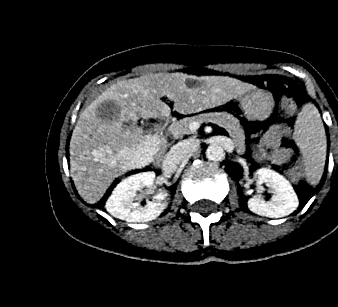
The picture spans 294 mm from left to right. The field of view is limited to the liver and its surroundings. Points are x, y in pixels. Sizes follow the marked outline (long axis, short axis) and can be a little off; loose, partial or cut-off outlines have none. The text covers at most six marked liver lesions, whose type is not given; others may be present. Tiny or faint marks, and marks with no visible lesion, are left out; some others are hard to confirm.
Liver CT, portal venous phase, axial slice, narrow liver window (level 80, width 200 HU).
FINDINGS: There are at least four marked areas on this slice; they are parts of at least three liver lesions. (1) Hyperattenuating lesion in the right liver lobe, subcapsular, at (145, 149). This slice passes near its lower end. (2a) Poorly enhancing, hypoattenuating part, 2.1 x 2.0 cm, in the right liver lobe, anteriorly, at (107, 111). (3) Oval hypoattenuating focal lesion, 1.4 x 1.0 cm, in the left lobe, at (191, 83). (2b) Hypoattenuating, poorly enhancing part, in the right lobe, at (128, 124). Lesion 1 is hyperattenuating to the liver parenchyma by about 40 HU (135 versus 95 HU).
Impression: Multiple liver lesions in both lobes.